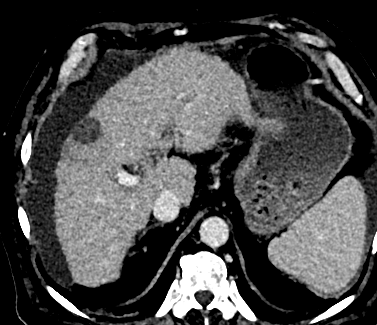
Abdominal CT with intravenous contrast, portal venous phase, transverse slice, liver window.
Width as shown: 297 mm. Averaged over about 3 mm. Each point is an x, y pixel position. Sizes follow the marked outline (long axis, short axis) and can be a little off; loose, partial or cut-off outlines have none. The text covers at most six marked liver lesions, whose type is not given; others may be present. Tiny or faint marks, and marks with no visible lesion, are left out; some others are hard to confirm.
- Findings: This slice shows a poorly enhancing, hypoattenuating lesion mainly in the right lobe, about 25 by 21 mm.
- Appearance: It measures about 40 HU against about 90 HU in the liver around it.
- Impression: Poorly enhancing, hypoattenuating lesion mainly in the right lobe, 2.5 cm on this slice.